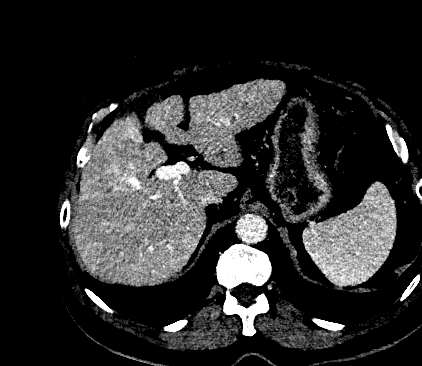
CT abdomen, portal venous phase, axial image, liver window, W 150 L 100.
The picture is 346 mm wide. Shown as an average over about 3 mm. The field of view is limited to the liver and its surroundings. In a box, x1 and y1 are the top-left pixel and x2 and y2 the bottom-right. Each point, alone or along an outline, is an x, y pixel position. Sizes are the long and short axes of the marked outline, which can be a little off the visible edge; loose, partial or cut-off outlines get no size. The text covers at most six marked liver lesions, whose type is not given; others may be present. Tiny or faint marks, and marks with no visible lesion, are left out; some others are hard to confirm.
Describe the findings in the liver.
This slice shows a hypoattenuating lesion in the liver, about 0.5 cm. At this size it is too small to characterize.
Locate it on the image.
Location on the image: x1=218 y1=152 x2=223 y2=156.